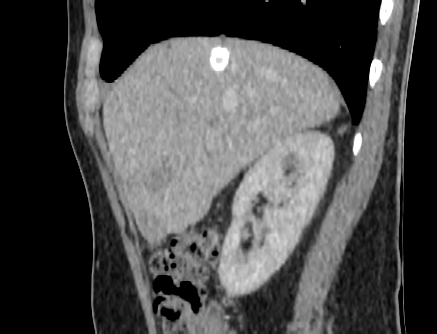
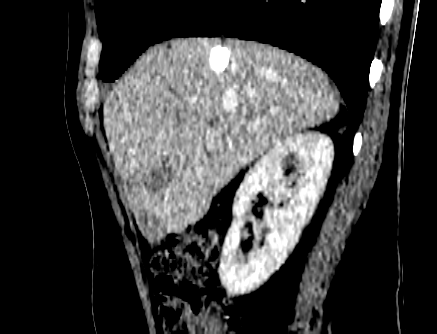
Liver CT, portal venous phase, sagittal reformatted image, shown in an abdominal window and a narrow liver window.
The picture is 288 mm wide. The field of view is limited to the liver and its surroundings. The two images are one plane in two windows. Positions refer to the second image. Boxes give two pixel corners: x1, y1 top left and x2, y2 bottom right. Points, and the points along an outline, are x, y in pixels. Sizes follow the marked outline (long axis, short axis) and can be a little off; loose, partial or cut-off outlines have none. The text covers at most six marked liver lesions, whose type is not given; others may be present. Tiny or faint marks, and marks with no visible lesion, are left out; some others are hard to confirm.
On this image: This plane shows two marked liver lesions. (1) Rounded hypoattenuating lesion, 21 by 18 mm, in the liver, within x1=143 y1=164 x2=172 y2=193. (2) Ovoid markedly hyperattenuating lesion, 17 by 13 mm, in the right hepatic lobe, within x1=210 y1=49 x2=228 y2=72. Lesion 1's attenuation is about 70 HU; the adjacent liver is about 100 HU.
Summary: Multiple liver lesions, up to 2.1 cm here.